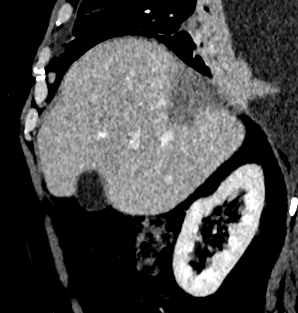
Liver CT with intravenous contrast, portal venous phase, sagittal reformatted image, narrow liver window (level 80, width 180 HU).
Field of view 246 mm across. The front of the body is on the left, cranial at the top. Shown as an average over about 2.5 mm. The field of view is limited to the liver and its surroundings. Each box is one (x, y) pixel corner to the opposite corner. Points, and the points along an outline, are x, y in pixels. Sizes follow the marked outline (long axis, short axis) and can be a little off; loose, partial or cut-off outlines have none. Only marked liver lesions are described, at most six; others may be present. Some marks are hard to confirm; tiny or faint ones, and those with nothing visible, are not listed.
There is a hypoattenuating lesion mostly in the right hepatic lobe, subcapsular, measuring about 51 by 48 mm. Its attenuation is about 70 HU; the adjacent liver is about 100 HU. Its bounding box is (167, 67) to (223, 126).